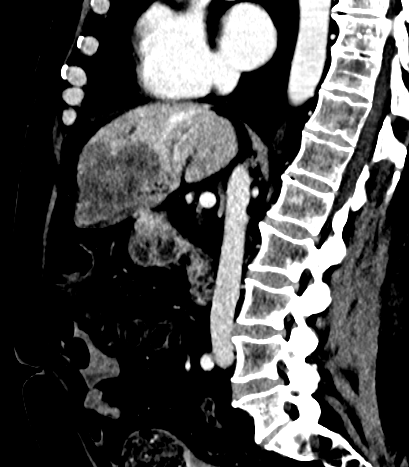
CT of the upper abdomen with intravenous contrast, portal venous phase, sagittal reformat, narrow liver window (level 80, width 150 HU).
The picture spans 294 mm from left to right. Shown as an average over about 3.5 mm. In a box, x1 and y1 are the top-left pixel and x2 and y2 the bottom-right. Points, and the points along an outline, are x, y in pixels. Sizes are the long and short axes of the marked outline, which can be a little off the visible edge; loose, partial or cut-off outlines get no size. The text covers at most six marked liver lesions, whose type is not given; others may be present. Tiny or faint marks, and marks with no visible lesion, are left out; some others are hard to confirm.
Findings: Round hypoattenuating, poorly enhancing mass in the left liver lobe, subcapsular, about 6.9 x 5.9 cm. Its attenuation is about 55 HU; the adjacent liver is about 90 HU. Outline: 116,135 120,135 128,142 145,143 157,154 159,163 157,180 147,189 141,204 134,212 126,213 117,219 108,219 103,216 87,217 82,210 79,188 81,154 88,143 95,139 109,139.
Impression: Round hypoattenuating, poorly enhancing mass, 6.9 cm, in the left liver lobe.